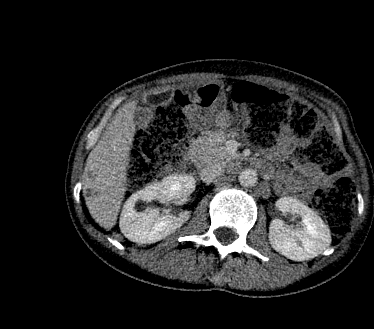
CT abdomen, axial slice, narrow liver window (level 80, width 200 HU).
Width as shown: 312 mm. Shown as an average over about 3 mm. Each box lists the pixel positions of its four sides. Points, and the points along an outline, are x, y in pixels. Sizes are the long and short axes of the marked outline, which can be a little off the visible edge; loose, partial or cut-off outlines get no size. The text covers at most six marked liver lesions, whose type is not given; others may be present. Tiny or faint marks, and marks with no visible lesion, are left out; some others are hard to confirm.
Hypoattenuating focal lesion in the right lobe, about 8 x 6 mm. Its bounding box is left=86, top=189, right=95, bottom=195.